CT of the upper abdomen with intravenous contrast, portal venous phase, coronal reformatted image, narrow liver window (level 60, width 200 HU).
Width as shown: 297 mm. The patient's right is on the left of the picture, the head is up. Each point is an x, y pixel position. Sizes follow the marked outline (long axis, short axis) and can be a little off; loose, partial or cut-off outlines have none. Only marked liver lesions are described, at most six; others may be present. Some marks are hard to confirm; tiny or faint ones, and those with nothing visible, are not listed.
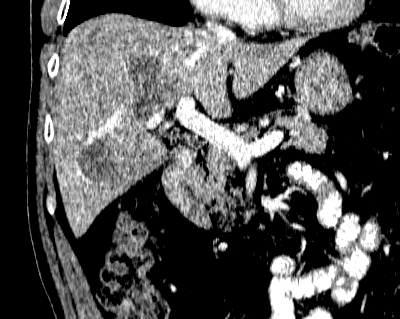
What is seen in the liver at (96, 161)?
Poorly enhancing, hypoattenuating mass lesion in the right hepatic lobe, about 39 x 31 mm. It measures about 45 HU against about 85 HU in the liver around it.
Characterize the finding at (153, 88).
Lobulated hypoattenuating mass lesion mostly in the right hepatic lobe, about 49 x 38 mm overall. It is hypoattenuating to the liver parenchyma by about 40 HU (50 versus 90 HU). It is partially enhancing, ranging from about 20 to 85 HU. It could be a cluster of lesions or two adjacent lesions that have merged.
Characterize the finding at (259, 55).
Hypoattenuating lesion in the left liver lobe.